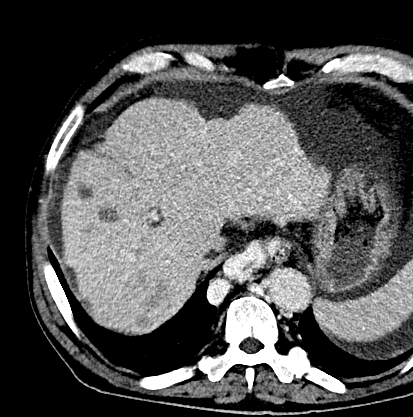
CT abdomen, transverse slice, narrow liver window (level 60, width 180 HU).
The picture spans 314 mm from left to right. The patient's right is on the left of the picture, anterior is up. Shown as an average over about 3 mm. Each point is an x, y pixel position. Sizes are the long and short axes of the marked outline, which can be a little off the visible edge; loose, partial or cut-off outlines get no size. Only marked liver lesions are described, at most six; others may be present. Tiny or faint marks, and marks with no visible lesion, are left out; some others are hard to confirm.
{"findings": "This slice shows three marked liver lesions. (1) Hypoattenuating lesion in the right lobe, toward the back, at (160, 293). (2) 16 by 12 mm oval hypoattenuating lesion in the right hepatic lobe, at (107, 214). (3) Round hypoattenuating lesion, 14 by 12 mm, in the right liver lobe, at (84, 191).", "appearance": "Lesion 1 measures about 75 HU against about 95 HU in the liver around it.", "impression": "Three liver lesions in the right lobe on this slice. All are hypoattenuating to the liver."}